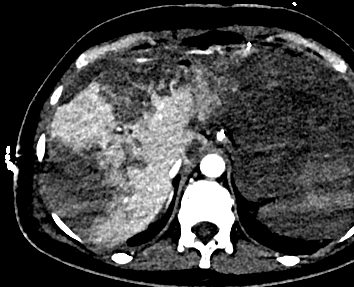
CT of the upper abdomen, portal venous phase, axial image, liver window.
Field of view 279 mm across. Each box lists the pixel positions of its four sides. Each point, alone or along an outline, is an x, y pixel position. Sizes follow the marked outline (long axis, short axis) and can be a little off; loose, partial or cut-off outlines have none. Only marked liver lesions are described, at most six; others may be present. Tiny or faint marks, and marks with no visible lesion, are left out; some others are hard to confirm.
{"findings": "This slice shows three marked areas, which belong to two liver lesions. (1a) Hypoattenuating part, 7.3 x 4.8 cm, in the right liver lobe, outline (92, 143) (102, 148) (93, 156) (93, 158) (102, 165) (111, 183) (113, 189) (113, 203) (109, 214) (98, 226) (94, 228) (85, 228) (80, 231) (72, 231) (63, 225) (52, 198) (52, 188) (48, 172) (48, 154) (55, 144) (66, 144) (74, 150) (82, 150). (1b) Hypoattenuating part, in the liver, at (124, 91). (2) Hypoattenuating focal lesion in the right liver lobe, at (128, 148).", "appearance": "Part 1a's attenuation is about 55 HU; the adjacent liver is about 110 HU. A markedly hyperattenuating focus of over 500 HU lies within it at (64, 225).", "impression": "Multiple liver lesions, up to 7.3 cm here. All are hypoattenuating to the liver."}